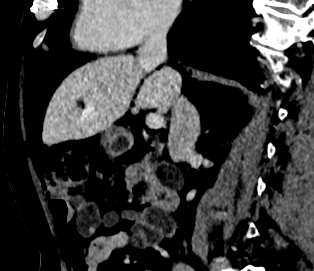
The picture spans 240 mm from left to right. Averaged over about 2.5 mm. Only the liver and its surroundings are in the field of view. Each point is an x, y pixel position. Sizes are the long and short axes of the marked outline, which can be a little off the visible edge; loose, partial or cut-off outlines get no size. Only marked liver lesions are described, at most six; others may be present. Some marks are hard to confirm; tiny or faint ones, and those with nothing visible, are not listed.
CT of the upper abdomen with intravenous contrast, portal venous phase, sagittal reformatted image, narrow liver window (level 90, width 180 HU).
A hypoattenuating focal lesion is seen in the left lobe; it measures about 9 by 7 mm on this plane. It is too small to characterize. Location on the image: (80, 103).